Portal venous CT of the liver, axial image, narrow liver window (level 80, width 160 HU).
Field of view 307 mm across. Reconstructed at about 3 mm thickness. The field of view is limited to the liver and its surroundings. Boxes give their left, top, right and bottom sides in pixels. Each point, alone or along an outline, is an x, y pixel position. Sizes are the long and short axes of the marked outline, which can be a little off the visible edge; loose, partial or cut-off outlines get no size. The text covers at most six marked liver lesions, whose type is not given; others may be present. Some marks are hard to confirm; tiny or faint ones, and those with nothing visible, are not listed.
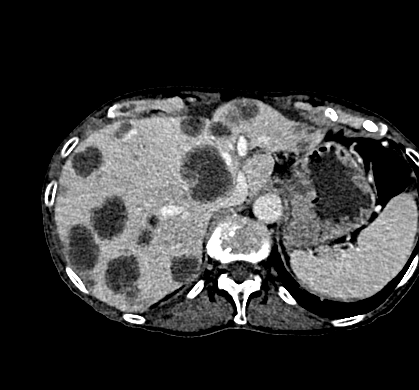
Findings: There are at least 11 marked areas on this slice; they are parts of at least six liver lesions. (1a) Poorly enhancing, hypoattenuating part, 69 x 30 mm overall, in the right lobe, outline (113, 196) (119, 197) (123, 201) (127, 210) (127, 219) (125, 226) (119, 234) (109, 239) (99, 238) (97, 240) (98, 260) (93, 270) (94, 282) (88, 285) (83, 277) (73, 269) (75, 263) (65, 254) (66, 236) (73, 226) (88, 225) (91, 211) (105, 199). (2) 44 x 37 mm hypoattenuating, poorly enhancing mass lesion in the liver, outline (200, 145) (210, 145) (217, 150) (231, 172) (234, 180) (233, 188) (228, 194) (211, 201) (199, 201) (192, 198) (189, 193) (188, 185) (181, 175) (181, 163) (183, 155) (185, 152) (193, 147). (1b) 39 x 28 mm ovoid hypoattenuating, poorly enhancing part in the right lobe, toward the back, outline (123, 254) (133, 255) (138, 260) (140, 266) (140, 276) (137, 282) (139, 301) (134, 305) (129, 305) (120, 295) (111, 291) (105, 284) (103, 278) (107, 263) (110, 260). (3) Lobulated hypoattenuating, poorly enhancing mass lesion, 41 x 19 mm overall, in the left hepatic lobe, subcapsular, outline (239, 97) (247, 97) (254, 100) (258, 105) (257, 114) (249, 120) (242, 120) (231, 123) (229, 125) (230, 134) (228, 136) (215, 137) (211, 134) (209, 125) (215, 121) (222, 120) (227, 107) (236, 98). (1c) 24 x 22 mm round hypoattenuating part in the right lobe, outline (88, 146) (95, 147) (99, 150) (102, 157) (102, 163) (96, 175) (82, 176) (75, 171) (71, 161) (76, 152). (1d) Poorly enhancing, hypoattenuating part, 23 x 19 mm, in the right hepatic lobe, toward the back, outline (183, 255) (193, 256) (197, 258) (198, 270) (189, 279) (183, 282) (178, 282) (172, 276) (171, 263) (174, 258). Part 1a's attenuation is about 35 HU; the adjacent liver is about 105 HU. Its outline is notched, as when neighboring lesions touch.
IMPRESSION: Multiple liver lesions in both lobes, up to 6.9 cm here.